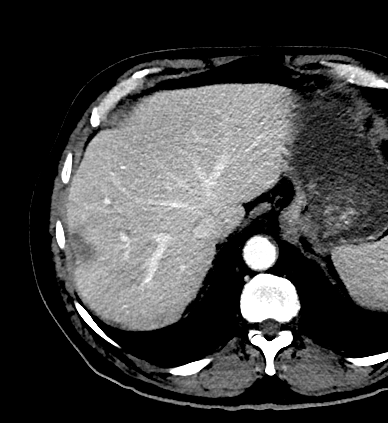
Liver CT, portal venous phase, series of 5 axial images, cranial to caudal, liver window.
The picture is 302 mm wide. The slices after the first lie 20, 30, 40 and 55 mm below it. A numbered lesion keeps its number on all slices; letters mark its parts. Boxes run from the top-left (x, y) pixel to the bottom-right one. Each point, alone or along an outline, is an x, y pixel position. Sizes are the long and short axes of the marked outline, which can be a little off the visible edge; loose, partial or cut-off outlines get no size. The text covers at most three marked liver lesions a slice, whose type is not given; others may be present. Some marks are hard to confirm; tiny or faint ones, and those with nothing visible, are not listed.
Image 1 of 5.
(1) Round hypoattenuating lesion in the right liver lobe. It is larger on the slices below. It measures about 60 HU against about 95 HU in the liver around it. It lies at (80, 251).
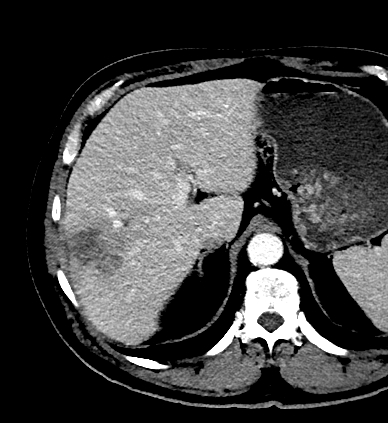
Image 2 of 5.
(1) There is a hypoattenuating mass in the right lobe. It is hypoattenuating to the liver parenchyma by about 30 HU (60 versus 90 HU). It lies at (95, 247).
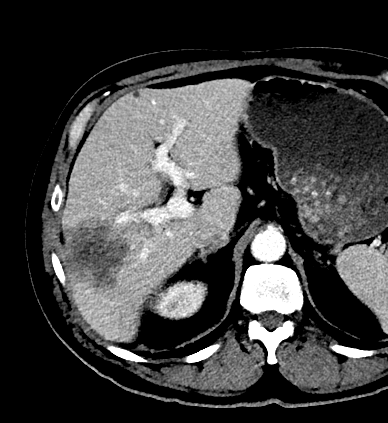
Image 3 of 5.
Two focal liver lesions are marked on this slice. (1) Rounded poorly enhancing, hypoattenuating mass, 56 x 53 mm, in the right hepatic lobe, within (63, 218) to (129, 288). (2) Hypoattenuating focal lesion, 5 mm, in the right hepatic lobe, toward the front, within (134, 92) to (138, 96). At this size, lesion 2 is too small to characterize. Lesion 1 measures about 55 HU against about 95 HU in the liver around it.
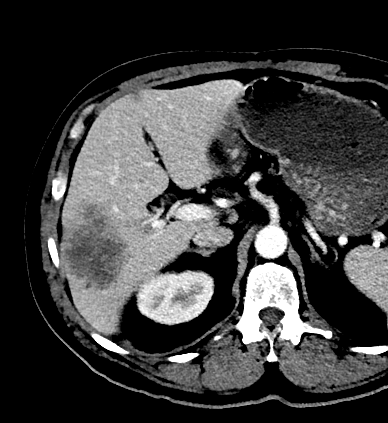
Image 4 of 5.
(1) An ovoid poorly enhancing, hypoattenuating mass lesion is seen in the right lobe; it measures about 67 x 51 mm on this slice. It is hypoattenuating to the liver parenchyma by about 40 HU (55 versus 95 HU). Its bounding box is (62, 204) to (127, 288).
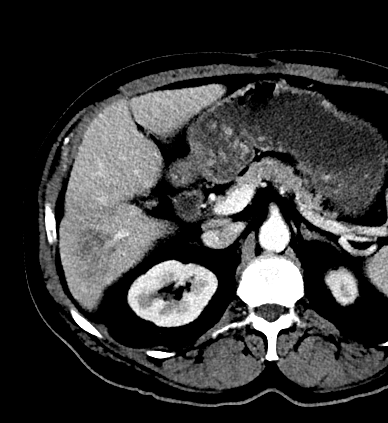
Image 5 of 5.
(1) A mildly hypoattenuating mass lesion is seen in the right liver lobe; it measures about 42 x 30 mm on this slice. Its attenuation is about 70 HU; the adjacent liver is about 85 HU. Location on the image: (76, 227) to (114, 279).
Summary: Two marked liver lesions are seen on these slices in the right lobe.